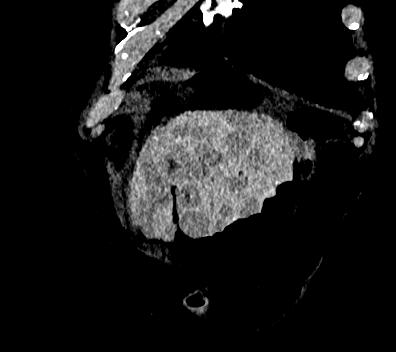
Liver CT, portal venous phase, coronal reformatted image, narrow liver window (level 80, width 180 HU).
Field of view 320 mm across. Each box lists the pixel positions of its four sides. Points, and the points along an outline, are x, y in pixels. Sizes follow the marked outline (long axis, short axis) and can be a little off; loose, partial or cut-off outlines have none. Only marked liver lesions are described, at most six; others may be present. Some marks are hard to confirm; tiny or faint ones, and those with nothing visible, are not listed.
This plane shows four marked areas that join into one lesion outside it. (1a) Large hypoattenuating part, mainly in the left lobe, at (201, 162). (1b) Mildly hypoattenuating part, 24 by 20 mm, in the left lobe, subcapsular, within left=179, top=210, right=210, bottom=236. (1c) Rounded hypoattenuating part, 13 by 11 mm, in the left lobe, within left=219, top=205, right=233, bottom=218. (1d) Mildly hypoattenuating part, in the left liver lobe, at (173, 129). Part 1a is hypoattenuating to the liver parenchyma by about 20 HU (75 versus 95 HU). It could be a cluster of lesions or two adjacent lesions that have merged.